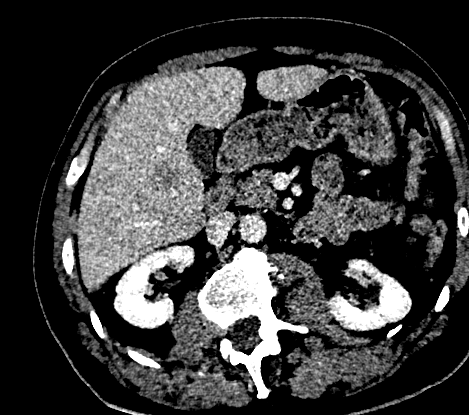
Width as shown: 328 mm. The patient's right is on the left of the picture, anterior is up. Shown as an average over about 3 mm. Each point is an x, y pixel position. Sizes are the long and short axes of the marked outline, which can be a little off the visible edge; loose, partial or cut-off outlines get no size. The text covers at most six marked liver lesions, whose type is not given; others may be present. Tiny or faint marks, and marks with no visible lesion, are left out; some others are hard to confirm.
CT of the liver with intravenous contrast, portal venous phase, axial slice, liver window, W 160 L 80.
{"findings": "This slice shows at least two marked areas that join into one lesion outside it. (1a) Hypoattenuating part, 22 x 20 mm, in the liver, at (164, 175). (1b) Faintly hypoattenuating part, in the right liver lobe, at (105, 182).", "appearance": "Part 1a's attenuation is about 75 HU; the adjacent liver is about 100 HU."}